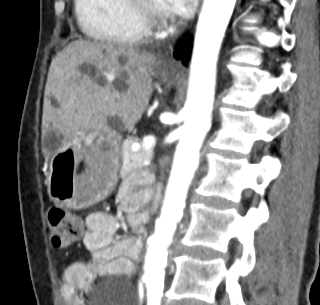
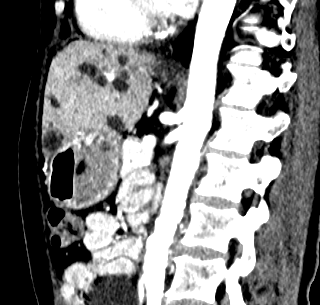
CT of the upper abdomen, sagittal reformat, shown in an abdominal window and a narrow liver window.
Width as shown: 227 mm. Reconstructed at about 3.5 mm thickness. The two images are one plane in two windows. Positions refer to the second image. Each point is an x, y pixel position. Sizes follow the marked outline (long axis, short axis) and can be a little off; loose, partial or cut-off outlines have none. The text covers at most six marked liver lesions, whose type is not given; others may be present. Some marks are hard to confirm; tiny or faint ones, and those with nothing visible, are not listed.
Findings: Four marked liver lesions are seen on this plane. (1) Hypoattenuating lesion, mainly in the left lobe, at (120, 77). (2) Oval hypoattenuating focal lesion in the left hepatic lobe, subcapsular, at (53, 142). This plane passes near its edge. (3) 14 by 11 mm ovoid hypoattenuating lesion in the left liver lobe, at (115, 122). (4) Ovoid hypoattenuating focal lesion, 10 by 6 mm, in the left hepatic lobe, at (53, 101). Lesion 1's attenuation is about 40 HU; the adjacent liver is about 95 HU. It is heterogeneous, ranging from about 10 to 115 HU. Its outline is notched, as when neighboring lesions touch. It is well defined.
Impression: Multiple liver lesions in the left lobe. All are hypoattenuating to the liver.